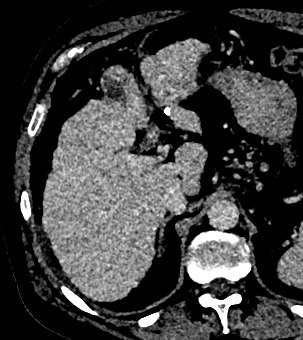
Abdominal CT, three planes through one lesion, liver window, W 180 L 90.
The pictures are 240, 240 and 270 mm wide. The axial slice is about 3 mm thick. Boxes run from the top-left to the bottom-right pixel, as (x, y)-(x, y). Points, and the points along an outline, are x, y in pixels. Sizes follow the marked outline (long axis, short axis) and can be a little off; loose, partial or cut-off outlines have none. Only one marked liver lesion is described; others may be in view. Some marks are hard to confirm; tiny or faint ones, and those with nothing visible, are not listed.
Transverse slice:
An ovoid hypoattenuating lesion is seen in the liver, abutting the liver capsule; it measures about 31 x 21 mm on this slice. It measures about 55 HU against about 100 HU in the liver around it. Its attenuation is heterogeneous, from about 20 to 105 HU. Outline: (112, 66) (120, 66) (128, 74) (129, 77) (129, 89) (127, 97) (122, 103) (119, 104) (113, 103) (107, 97) (104, 91) (104, 79) (106, 72).
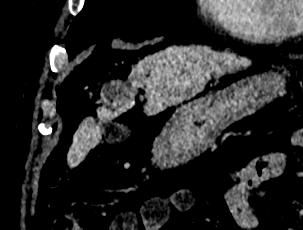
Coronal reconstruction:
Position: (116, 97).
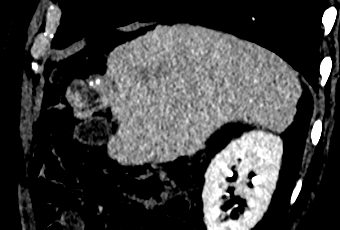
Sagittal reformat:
30 x 27 mm. Its outline runs through (71, 82) (86, 82) (91, 87) (97, 88) (97, 90) (101, 92) (101, 95) (99, 96) (98, 100) (98, 107) (96, 107) (91, 114) (73, 115) (73, 107) (71, 106) (70, 97) (67, 95) (67, 90).
IMPRESSION: Ovoid hypoattenuating lesion in the liver.